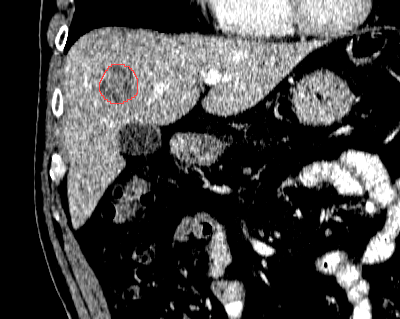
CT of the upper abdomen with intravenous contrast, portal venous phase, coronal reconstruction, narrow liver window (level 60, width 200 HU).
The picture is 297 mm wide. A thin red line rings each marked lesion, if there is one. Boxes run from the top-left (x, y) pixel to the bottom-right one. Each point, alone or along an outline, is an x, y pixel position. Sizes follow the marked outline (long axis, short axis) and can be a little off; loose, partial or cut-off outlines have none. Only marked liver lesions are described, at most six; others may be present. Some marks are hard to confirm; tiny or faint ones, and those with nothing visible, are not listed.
{"findings": "Round hypoattenuating focal lesion in the right lobe, about 29 x 28 mm.", "appearance": "It measures about 55 HU against about 85 HU in the liver around it.", "impression": "Round hypoattenuating focal lesion, 2.9 cm, in the right lobe."}